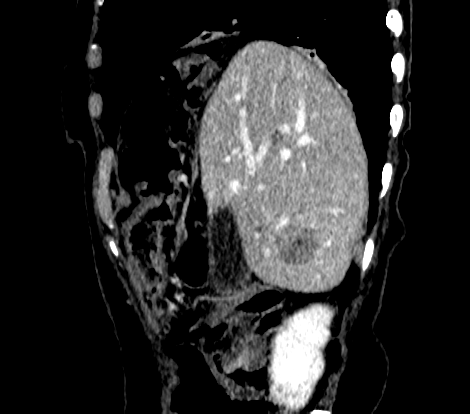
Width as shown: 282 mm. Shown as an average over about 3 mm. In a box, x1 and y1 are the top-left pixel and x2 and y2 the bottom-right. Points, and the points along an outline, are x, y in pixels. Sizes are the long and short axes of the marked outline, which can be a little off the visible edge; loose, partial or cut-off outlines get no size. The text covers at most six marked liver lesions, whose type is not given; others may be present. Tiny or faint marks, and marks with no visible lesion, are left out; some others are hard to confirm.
CT abdomen, portal venous phase, sagittal reformat, narrow liver window (level 90, width 180 HU).
Description: There is a rounded hypoattenuating lesion in the right liver lobe, measuring about 2.6 x 2.4 cm. It measures about 85 HU against about 115 HU in the liver around it. Outline: 290,223 300,225 301,227 311,228 314,233 317,247 312,258 307,263 288,264 280,258 278,238 283,228.
IMPRESSION: Rounded hypoattenuating lesion in the right liver lobe, up to 2.6 cm here.